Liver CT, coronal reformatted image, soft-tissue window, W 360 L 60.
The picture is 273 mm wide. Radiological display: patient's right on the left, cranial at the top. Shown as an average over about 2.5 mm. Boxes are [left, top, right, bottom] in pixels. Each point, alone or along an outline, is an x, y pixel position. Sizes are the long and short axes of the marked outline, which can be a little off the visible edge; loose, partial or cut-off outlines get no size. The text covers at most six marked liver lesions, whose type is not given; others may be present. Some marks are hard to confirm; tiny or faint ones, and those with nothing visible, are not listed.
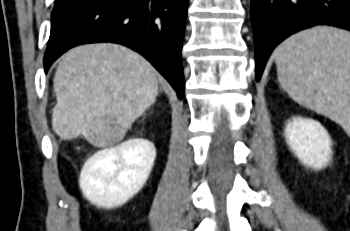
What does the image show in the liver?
This plane shows a hypoattenuating focal lesion in the right lobe.
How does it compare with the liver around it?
Its attenuation is about 95 HU; the adjacent liver is about 120 HU.
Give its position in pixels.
Location on the image: (106, 128).